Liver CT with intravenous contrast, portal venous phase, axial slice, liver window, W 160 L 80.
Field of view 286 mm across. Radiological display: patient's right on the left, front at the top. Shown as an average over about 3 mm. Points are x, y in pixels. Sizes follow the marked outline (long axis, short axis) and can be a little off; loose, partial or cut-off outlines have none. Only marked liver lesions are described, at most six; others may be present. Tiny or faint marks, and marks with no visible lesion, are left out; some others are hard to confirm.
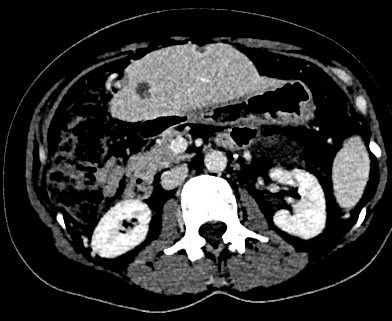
- Findings: Two focal liver lesions are marked on this slice. (1) Round hypoattenuating, poorly enhancing focal lesion, 12 x 10 mm, in the liver, at (142, 89). (2) 8 x 4 mm hypoattenuating lesion in the left lobe, subcapsular, at (199, 48). Lesion 2 is too small to characterize.
- Appearance: Lesion 1's attenuation is about 45 HU; the adjacent liver is about 100 HU. Its margin is well defined.
- Impression: Multiple liver lesions, up to 1.2 cm here.